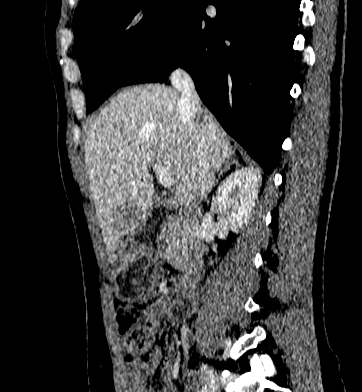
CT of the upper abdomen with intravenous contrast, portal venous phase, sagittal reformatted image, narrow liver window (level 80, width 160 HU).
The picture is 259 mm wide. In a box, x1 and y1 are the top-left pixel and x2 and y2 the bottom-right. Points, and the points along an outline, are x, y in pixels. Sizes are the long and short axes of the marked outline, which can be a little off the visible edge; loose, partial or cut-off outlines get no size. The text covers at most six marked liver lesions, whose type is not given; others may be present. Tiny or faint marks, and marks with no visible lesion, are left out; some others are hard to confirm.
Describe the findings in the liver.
Two marked liver lesions are seen on this plane. (1) 2.3 x 2.0 cm round hypoattenuating lesion in the liver, within x1=113 y1=201 x2=142 y2=231. (2) Hypoattenuating lesion, in the liver, at (199, 119). This plane passes near its edge.
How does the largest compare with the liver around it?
Lesion 1 is hypoattenuating to the liver parenchyma by about 20 HU (75 versus 95 HU).